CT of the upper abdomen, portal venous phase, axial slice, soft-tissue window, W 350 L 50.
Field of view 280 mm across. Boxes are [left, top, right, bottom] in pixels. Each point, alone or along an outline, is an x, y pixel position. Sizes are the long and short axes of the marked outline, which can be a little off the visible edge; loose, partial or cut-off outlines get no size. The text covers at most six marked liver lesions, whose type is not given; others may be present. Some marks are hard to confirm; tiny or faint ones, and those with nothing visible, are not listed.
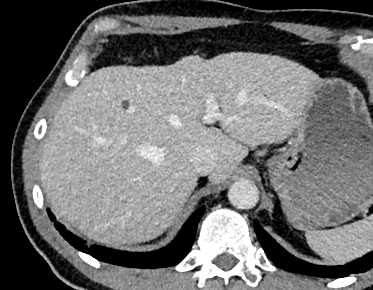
This slice shows a hypoattenuating lesion in the right lobe, about 8 by 6 mm. It is too small to characterize. Its outline runs through 124,100 128,102 128,107 126,109 124,109 122,106 122,102.